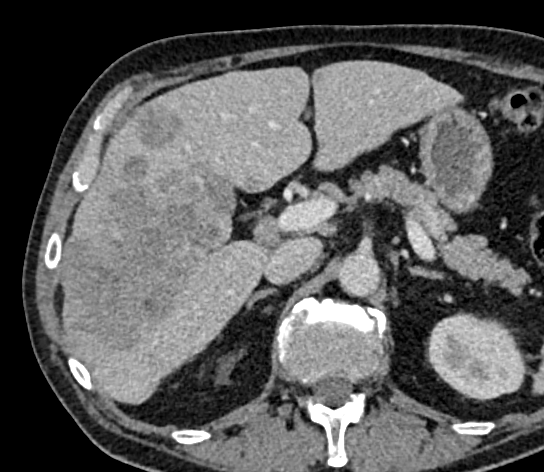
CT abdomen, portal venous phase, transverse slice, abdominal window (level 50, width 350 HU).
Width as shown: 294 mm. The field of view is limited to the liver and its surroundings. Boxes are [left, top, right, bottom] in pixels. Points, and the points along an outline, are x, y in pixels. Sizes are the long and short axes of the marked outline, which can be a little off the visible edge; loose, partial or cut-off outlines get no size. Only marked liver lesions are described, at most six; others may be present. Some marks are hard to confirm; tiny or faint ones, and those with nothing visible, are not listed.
Findings: One marked liver lesion appears as at least two separate parts on this slice. (1a) Hypoattenuating part, 11.7 x 6.6 cm, in the right hepatic lobe, within [61, 157, 233, 351]. (1b) 2.5 x 2.4 cm round hypoattenuating part mainly in the right lobe, within [137, 105, 181, 148]. Part 1a measures about 70 HU against about 100 HU in the liver around it.